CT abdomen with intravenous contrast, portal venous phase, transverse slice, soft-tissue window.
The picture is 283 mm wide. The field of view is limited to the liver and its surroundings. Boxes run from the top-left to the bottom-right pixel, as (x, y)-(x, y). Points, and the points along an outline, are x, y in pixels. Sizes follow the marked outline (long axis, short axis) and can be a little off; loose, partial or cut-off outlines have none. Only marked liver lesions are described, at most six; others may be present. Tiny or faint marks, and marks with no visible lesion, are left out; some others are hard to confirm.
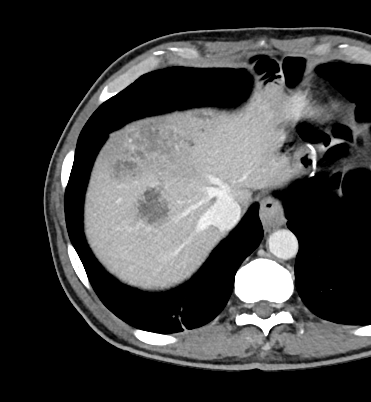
Findings: At least two marked liver lesions are seen on this slice. (1) 61 x 36 mm hypoattenuating lesion mainly in the right lobe, within (106, 121)-(179, 180). (2) Round hypoattenuating focal lesion, 29 x 25 mm, in the right liver lobe, within (136, 188)-(168, 224). Lesion 1 measures about 85 HU against about 110 HU in the liver around it.
IMPRESSION: Multiple liver lesions in the right lobe, up to 6.1 cm here.